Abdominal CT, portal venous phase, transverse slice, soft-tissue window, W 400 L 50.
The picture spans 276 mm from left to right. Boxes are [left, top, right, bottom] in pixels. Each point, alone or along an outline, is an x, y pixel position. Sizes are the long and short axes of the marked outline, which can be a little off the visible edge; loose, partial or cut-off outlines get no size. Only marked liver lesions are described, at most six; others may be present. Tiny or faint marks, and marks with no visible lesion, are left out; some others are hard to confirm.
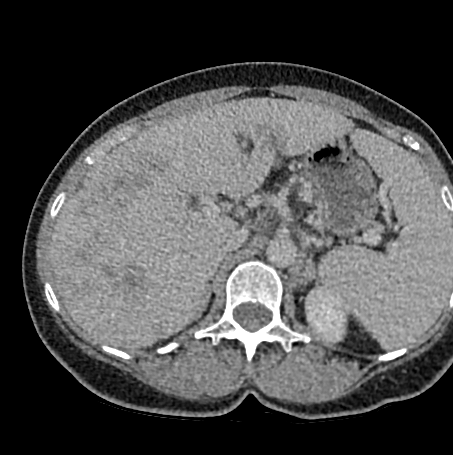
FINDINGS: There are at least five marked areas on this slice; they are parts of at least two liver lesions. (1a) Hypoattenuating part, mostly in the right hepatic lobe, at (113, 194). (1b) Lobulated hypoattenuating, poorly enhancing part, 25 x 15 mm overall, in the right hepatic lobe, within [106, 268, 144, 292]. (1c) Hypoattenuating part, in the right hepatic lobe, at (90, 250). (2) Hypoattenuating, poorly enhancing focal lesion in the left liver lobe, at (275, 140). (1d) Hypoattenuating part, in the right lobe, at (85, 210). Part 1a is hypoattenuating to the liver parenchyma by about 20 HU (70 versus 90 HU). It enhances unevenly, from about 40 to 100 HU. Its outline is notched, as when neighboring lesions touch.
Conclusion: Multiple liver lesions in both lobes. All are hypoattenuating to the liver.